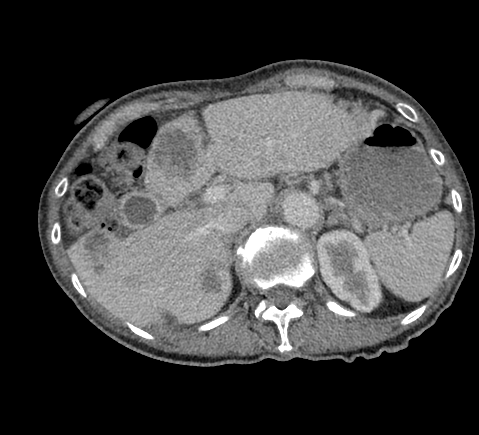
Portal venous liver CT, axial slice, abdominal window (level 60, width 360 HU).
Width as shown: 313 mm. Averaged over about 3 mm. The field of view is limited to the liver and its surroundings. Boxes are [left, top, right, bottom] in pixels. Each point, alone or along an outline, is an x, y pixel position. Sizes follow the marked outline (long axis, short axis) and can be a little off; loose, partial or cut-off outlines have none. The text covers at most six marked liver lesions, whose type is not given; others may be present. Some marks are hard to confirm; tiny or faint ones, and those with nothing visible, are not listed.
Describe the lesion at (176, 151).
Poorly enhancing, hypoattenuating mass lesion mostly in the right hepatic lobe, about 37 by 32 mm. It measures about 50 HU against about 100 HU in the liver around it.
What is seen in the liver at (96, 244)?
Lobulated hypoattenuating, poorly enhancing lesion in the right lobe, about 27 by 17 mm overall. It measures about 45 HU against about 100 HU in the liver around it. It may consist of adjoining lesions.
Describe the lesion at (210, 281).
Poorly enhancing, hypoattenuating lesion in the right lobe, posteriorly, about 18 by 15 mm. It measures about 55 HU against about 100 HU in the liver around it.